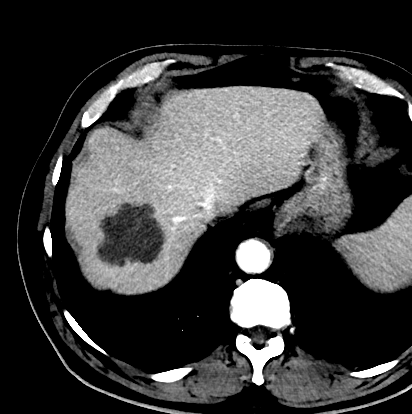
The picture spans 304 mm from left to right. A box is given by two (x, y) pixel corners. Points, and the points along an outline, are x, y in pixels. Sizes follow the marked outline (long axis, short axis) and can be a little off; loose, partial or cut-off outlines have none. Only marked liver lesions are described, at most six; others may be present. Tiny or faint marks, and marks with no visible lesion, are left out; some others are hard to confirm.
Liver CT, portal venous phase, axial slice, liver window, W 150 L 70.
{"findings": "This slice shows a hypoattenuating lesion in the right hepatic lobe, about 55 by 49 mm.", "appearance": "It measures about 25 HU against about 95 HU in the liver around it.", "position": "Its edge follows (123, 203) (148, 204) (154, 210) (153, 216) (162, 229) (164, 241) (158, 257) (151, 262) (127, 262) (122, 265) (116, 265) (104, 262) (98, 256) (98, 247) (103, 239) (100, 222) (104, 217) (112, 214).", "impression": "Hypoattenuating lesion in the right hepatic lobe, 5.5 cm on this slice."}